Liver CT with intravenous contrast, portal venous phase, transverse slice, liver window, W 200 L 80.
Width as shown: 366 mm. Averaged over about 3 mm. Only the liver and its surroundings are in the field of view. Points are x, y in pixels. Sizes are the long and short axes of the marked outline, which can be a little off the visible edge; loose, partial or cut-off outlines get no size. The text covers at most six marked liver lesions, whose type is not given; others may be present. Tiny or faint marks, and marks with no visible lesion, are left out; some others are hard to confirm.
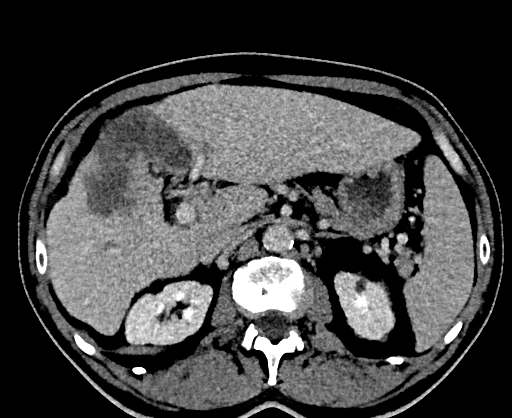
FINDINGS: A poorly enhancing, hypoattenuating mass lesion is seen mainly in the right lobe; it measures about 83 x 53 mm overall on this slice. It measures about 45 HU against about 95 HU in the liver around it. Its outline is notched, as when neighboring lesions touch.
IMPRESSION: Poorly enhancing, hypoattenuating mass lesion, 8.3 cm, mainly in the right lobe.